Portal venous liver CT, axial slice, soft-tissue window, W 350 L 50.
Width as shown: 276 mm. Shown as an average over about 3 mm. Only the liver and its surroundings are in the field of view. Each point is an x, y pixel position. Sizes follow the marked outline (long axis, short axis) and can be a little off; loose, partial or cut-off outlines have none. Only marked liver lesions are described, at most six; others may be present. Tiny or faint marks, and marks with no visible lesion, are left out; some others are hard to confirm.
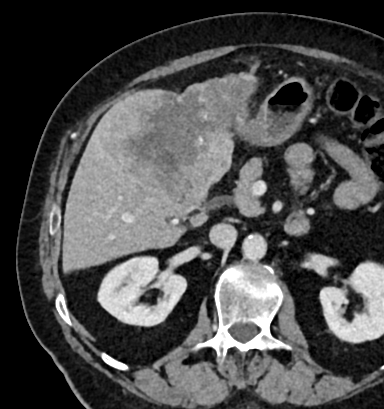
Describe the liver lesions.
This slice shows a large lobulated hypoattenuating lesion in the liver.
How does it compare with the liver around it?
It is hypoattenuating to the liver parenchyma by about 40 HU (55 versus 95 HU). It is partially enhancing, ranging from about 30 to 90 HU. It could be a cluster of lesions or two adjacent lesions that have merged.
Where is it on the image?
Position: (165, 150).